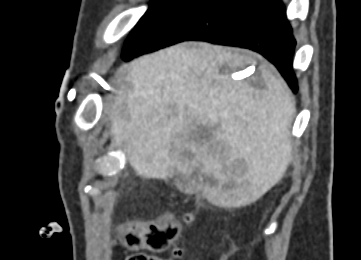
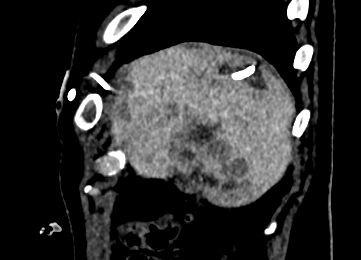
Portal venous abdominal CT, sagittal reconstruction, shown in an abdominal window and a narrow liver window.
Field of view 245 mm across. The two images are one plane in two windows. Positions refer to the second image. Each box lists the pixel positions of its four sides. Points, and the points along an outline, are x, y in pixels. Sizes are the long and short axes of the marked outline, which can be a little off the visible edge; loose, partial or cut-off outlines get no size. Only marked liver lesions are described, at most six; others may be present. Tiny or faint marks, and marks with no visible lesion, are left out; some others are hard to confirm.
- Findings: There are five marked areas on this plane; they are parts of four liver lesions. (1a) 88 x 50 mm hypoattenuating part in the right hepatic lobe, subcapsular, outline (167, 102) (176, 103) (181, 115) (198, 116) (216, 125) (220, 136) (227, 141) (236, 155) (246, 160) (252, 181) (252, 198) (230, 204) (215, 204) (195, 190) (181, 189) (172, 178) (164, 176) (163, 171) (170, 162) (168, 144) (171, 122) (163, 115) (163, 107). (2) Hypoattenuating lesion, in the right liver lobe, toward the back, at (255, 79). This plane passes near its edge. (3) Round hypoattenuating focal lesion, in the right liver lobe, toward the front, at (122, 111). Only its margin lies in this plane. (4) Hypoattenuating lesion, in the right liver lobe, at (125, 85). (1b) Hypoattenuating part, 5 mm, in the right hepatic lobe, within left=145, top=156, right=150, bottom=162.
- Appearance: Part 1a is hypoattenuating to the liver parenchyma by about 40 HU (75 versus 115 HU). It enhances only in part, measuring from about 35 to 105 HU.
- Impression: Multiple liver lesions in the right lobe, up to 8.8 cm here. All are hypoattenuating to the liver.